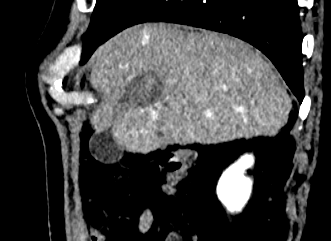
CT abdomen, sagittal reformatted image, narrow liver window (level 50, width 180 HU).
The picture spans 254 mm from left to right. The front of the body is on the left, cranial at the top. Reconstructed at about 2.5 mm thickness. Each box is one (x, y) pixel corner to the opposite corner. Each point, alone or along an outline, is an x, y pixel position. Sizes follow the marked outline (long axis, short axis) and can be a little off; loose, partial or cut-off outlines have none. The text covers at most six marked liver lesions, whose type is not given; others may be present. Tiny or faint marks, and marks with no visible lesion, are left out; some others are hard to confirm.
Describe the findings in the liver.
This plane shows an oval hypoattenuating lesion in the right lobe, about 3.7 x 2.7 cm.
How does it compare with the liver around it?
It measures about 35 HU against about 60 HU in the liver around it.
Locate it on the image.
Position: (119, 69) to (162, 107).